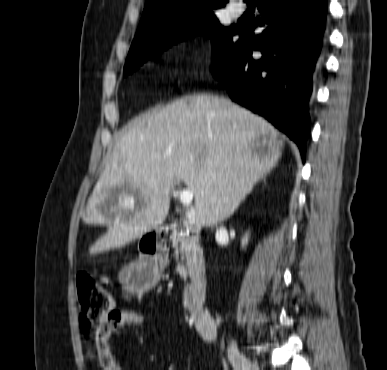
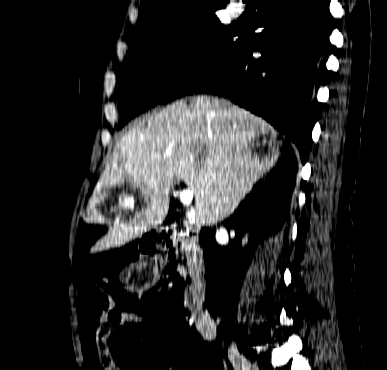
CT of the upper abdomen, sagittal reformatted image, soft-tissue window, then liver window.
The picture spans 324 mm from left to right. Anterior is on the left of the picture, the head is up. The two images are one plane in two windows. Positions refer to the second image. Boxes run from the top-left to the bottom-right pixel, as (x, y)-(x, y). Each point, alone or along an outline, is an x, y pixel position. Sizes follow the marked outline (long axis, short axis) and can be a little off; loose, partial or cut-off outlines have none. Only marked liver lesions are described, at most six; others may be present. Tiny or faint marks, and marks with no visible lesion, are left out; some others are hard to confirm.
Findings: This plane shows four marked liver lesions. (1) Hypoattenuating mass lesion mainly in the left lobe, at (123, 202). (2) Rounded hypoattenuating lesion, 29 by 26 mm, in the liver, outline (258, 128) (271, 128) (271, 130) (274, 131) (275, 139) (279, 143) (278, 151) (273, 151) (272, 154) (270, 154) (269, 157) (266, 158) (266, 160) (259, 160) (259, 158) (254, 157) (254, 155) (251, 154) (250, 151) (251, 137) (253, 136) (255, 131) (258, 130). (3) Hypoattenuating lesion in the liver, at (200, 150). (4) Hypoattenuating lesion, in the liver, at (188, 100). This plane passes near its edge. Lesion 1 is hypoattenuating to the liver parenchyma by about 50 HU (60 versus 110 HU). It is heterogeneous, ranging from about 25 to 125 HU.
Summary: Four liver lesions on this plane. All are hypoattenuating to the liver.